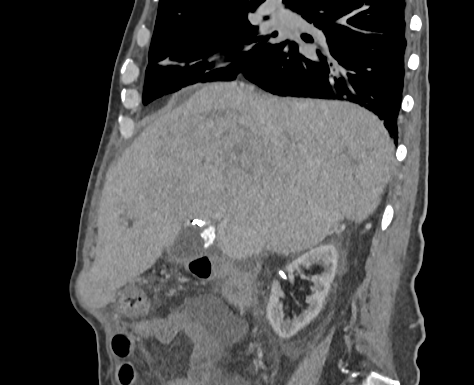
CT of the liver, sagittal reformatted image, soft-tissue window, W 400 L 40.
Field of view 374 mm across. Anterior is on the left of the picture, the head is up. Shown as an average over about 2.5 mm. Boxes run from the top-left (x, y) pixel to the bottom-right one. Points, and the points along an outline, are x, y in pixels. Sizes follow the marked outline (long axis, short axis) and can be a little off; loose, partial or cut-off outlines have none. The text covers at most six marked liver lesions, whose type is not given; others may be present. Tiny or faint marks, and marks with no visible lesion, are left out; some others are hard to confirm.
{"findings": "Large lobulated heterogeneous mass in the liver.", "appearance": "It may consist of adjoining lesions.", "position": "(239, 151).", "impression": "Large lobulated heterogeneous mass in the liver on this plane."}